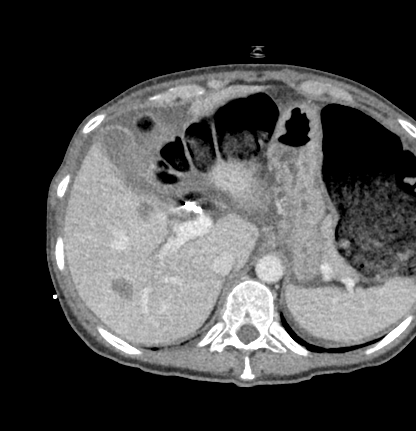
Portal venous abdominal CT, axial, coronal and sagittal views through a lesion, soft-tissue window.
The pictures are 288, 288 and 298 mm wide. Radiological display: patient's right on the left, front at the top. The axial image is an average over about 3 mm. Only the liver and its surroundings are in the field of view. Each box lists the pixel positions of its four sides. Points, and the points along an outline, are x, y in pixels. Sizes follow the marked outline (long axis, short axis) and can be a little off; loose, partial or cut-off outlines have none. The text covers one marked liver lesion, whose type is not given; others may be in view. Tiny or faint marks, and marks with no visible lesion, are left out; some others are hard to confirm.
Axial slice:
This slice shows a round hypoattenuating focal lesion in the right lobe, about 13 by 12 mm. Its attenuation is about 60 HU; the adjacent liver is about 125 HU. Outline: (145, 201) (151, 203) (153, 206) (153, 213) (146, 220) (142, 219) (137, 213) (137, 207) (141, 202).
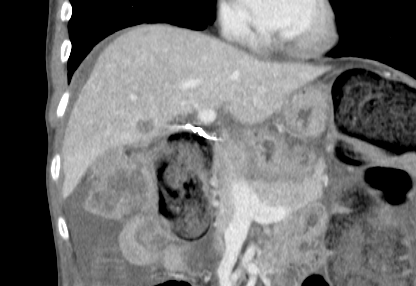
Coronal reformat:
13 by 12 mm. Outline: (145, 119) (150, 119) (153, 123) (153, 129) (149, 134) (141, 134) (137, 129) (137, 121).
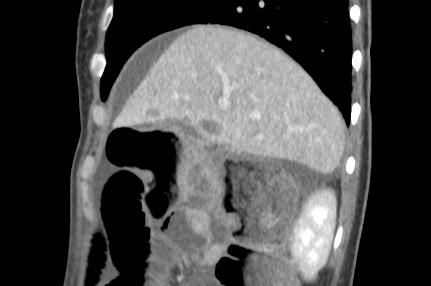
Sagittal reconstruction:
16 by 11 mm. Outline: (204, 119) (216, 121) (220, 127) (219, 134) (212, 135) (203, 131) (201, 121).
Conclusion: The lesion is 1.2 x 1.4 x 1.2 cm in extent (transverse x anteroposterior x craniocaudal), about 1 mL.